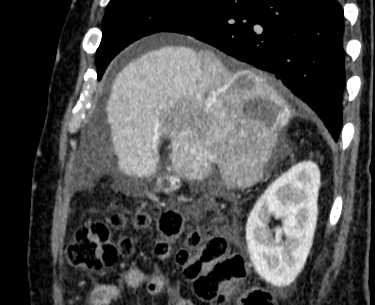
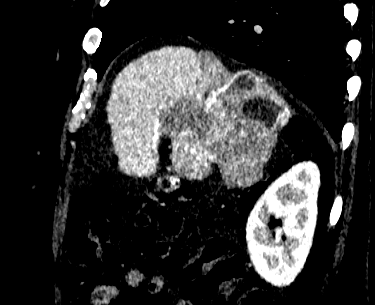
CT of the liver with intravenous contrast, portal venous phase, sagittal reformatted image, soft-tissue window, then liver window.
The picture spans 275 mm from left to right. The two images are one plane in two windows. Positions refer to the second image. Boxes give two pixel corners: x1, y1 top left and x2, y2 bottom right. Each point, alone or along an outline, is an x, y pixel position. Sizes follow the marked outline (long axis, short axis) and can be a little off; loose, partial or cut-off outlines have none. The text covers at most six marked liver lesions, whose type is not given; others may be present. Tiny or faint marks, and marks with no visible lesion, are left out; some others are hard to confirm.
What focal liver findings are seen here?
Two marked liver lesions are seen on this plane. (1) Large hypoattenuating lesion, in the right liver lobe, at (259, 111). (2) Rounded hypoattenuating mass, 39 by 33 mm, in the right lobe, within x1=160 y1=97 x2=212 y2=142.